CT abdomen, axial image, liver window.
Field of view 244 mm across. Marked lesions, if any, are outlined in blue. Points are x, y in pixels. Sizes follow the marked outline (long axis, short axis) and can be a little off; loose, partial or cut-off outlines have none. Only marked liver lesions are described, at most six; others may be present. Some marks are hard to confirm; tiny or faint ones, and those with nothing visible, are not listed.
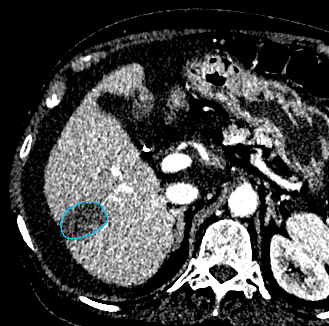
{"findings": "An ovoid hypoattenuating mass lesion is seen in the right hepatic lobe, toward the back; it measures about 3.4 x 2.4 cm on this slice.", "appearance": "Its attenuation is about 60 HU; the adjacent liver is about 115 HU.", "impression": "Ovoid hypoattenuating mass lesion in the right hepatic lobe, up to 3.4 cm here."}